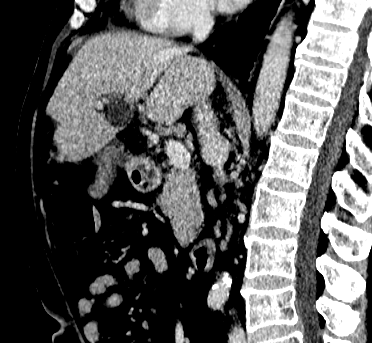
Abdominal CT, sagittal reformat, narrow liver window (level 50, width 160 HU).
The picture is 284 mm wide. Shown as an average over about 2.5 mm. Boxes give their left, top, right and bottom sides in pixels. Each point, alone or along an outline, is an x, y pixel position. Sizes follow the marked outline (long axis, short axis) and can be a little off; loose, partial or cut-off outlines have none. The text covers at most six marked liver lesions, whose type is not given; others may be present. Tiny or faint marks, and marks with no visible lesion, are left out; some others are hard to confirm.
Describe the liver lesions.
This plane shows a round hypoattenuating lesion in the left hepatic lobe, abutting the liver capsule, about 23 by 21 mm.
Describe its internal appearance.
Its attenuation is about 0 HU; the adjacent liver is about 60 HU.
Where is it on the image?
Outline: (115, 98) (121, 98) (130, 106) (130, 119) (124, 126) (113, 126) (105, 118) (107, 106) (109, 102) (114, 100).